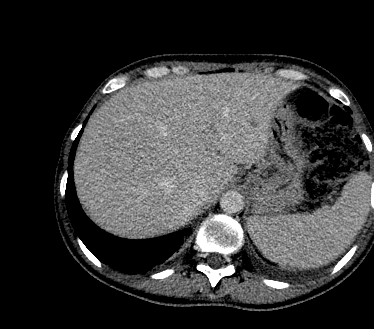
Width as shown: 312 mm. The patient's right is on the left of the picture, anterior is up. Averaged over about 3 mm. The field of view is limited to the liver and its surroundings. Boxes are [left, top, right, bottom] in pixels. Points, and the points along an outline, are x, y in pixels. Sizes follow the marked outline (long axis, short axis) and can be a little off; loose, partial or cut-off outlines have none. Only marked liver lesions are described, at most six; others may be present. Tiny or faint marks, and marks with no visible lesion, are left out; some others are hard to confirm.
CT abdomen, transverse slice, liver window.
{"findings": "There is a hypoattenuating lesion in the left hepatic lobe. It is larger on the slices above.", "position": "(253, 123).", "impression": "Hypoattenuating lesion in the left hepatic lobe on this slice."}